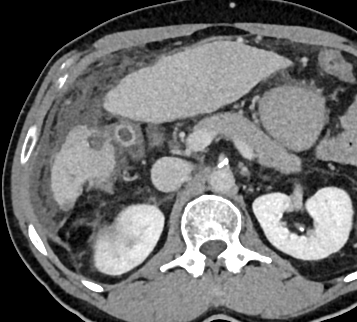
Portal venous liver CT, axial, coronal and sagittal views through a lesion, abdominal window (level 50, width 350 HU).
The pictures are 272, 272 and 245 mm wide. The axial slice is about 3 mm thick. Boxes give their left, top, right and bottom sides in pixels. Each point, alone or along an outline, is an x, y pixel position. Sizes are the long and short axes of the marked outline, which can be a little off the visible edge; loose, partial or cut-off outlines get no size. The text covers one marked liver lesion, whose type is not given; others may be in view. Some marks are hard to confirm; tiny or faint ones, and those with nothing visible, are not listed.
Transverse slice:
Rounded hypoattenuating lesion in the right lobe, about 14 by 14 mm. It measures about 35 HU against about 100 HU in the liver around it. It is well circumscribed. Its bounding box is left=87, top=133, right=105, bottom=150.
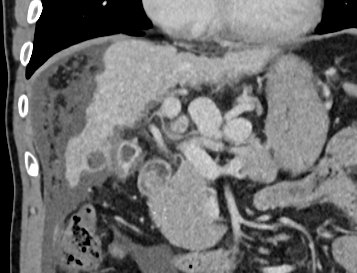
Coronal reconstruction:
15 by 13 mm. Position: left=87, top=151, right=105, bottom=168.
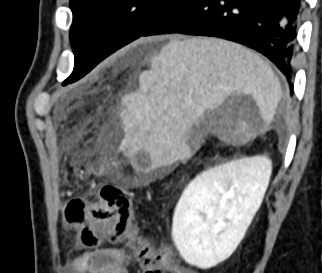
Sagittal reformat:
15 by 13 mm. Location on the image: left=133, top=150, right=150, bottom=167.
Conclusion: The lesion has a longest axial diameter of 14 mm over all slices, spans 15 mm from top to bottom and holds about 1.4 mL.